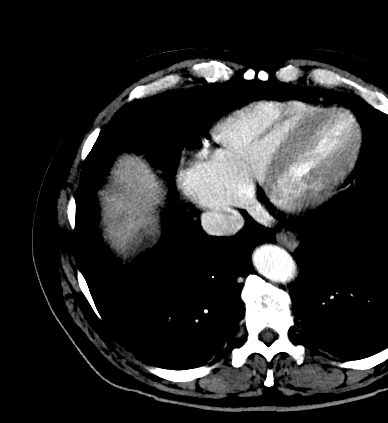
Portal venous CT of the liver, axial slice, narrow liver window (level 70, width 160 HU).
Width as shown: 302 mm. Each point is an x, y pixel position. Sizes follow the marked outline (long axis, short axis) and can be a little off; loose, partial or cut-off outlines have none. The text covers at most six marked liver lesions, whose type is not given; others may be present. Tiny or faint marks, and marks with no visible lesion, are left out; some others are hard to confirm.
Findings: This slice shows a hypoattenuating focal lesion in the right hepatic lobe. It is hypoattenuating to the liver parenchyma by about 40 HU (30 versus 70 HU). It lies at (144, 240).
IMPRESSION: Hypoattenuating focal lesion in the right hepatic lobe on this slice.